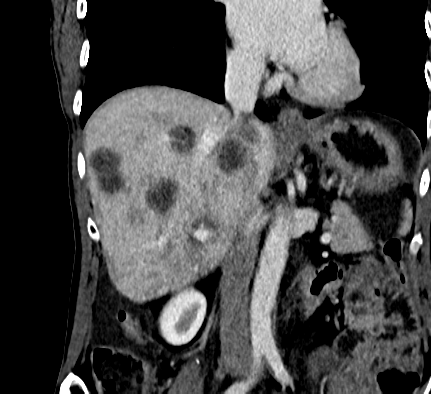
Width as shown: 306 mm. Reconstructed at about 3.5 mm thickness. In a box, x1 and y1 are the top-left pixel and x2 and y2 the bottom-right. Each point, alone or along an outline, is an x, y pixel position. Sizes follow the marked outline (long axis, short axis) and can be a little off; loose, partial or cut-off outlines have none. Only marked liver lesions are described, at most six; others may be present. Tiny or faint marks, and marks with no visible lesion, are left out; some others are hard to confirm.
Portal venous abdominal CT, coronal reformatted image, liver window.
This plane shows four marked areas, which belong to three liver lesions. (1a) Ovoid poorly enhancing, hypoattenuating part, 38 x 24 mm, in the right lobe, outline 98,148 109,148 110,150 117,152 120,158 120,171 129,191 116,192 115,194 106,194 98,188 89,163 90,155. (2) Oval poorly enhancing, hypoattenuating mass lesion, 38 x 24 mm, in the liver, outline 243,126 252,127 255,131 255,139 249,145 246,163 240,170 234,172 222,171 217,163 218,145 227,138 236,137 240,128. (1b) Hypoattenuating, poorly enhancing part, 28 x 23 mm, in the right liver lobe, outline 161,178 172,179 177,185 174,205 166,216 159,216 149,211 145,201 145,193 150,183. (3) Round poorly enhancing, hypoattenuating lesion, in the right hepatic lobe, at (183, 137). Only its margin lies in this plane. Part 1a is hypoattenuating to the liver parenchyma by about 50 HU (45 versus 95 HU).